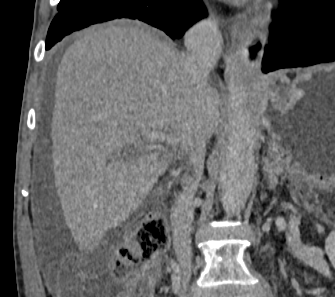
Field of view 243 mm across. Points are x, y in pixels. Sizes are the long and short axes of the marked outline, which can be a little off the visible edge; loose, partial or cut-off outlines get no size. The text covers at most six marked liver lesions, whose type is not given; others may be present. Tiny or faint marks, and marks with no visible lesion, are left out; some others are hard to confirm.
Abdominal CT, coronal reformatted image, soft-tissue window, W 360 L 60.
- Findings: A hypoattenuating lesion is seen in the right lobe.
- Appearance: It is hypoattenuating to the liver parenchyma by about 35 HU (35 versus 70 HU).
- Position: (128, 154).
- Impression: Hypoattenuating lesion in the right lobe.